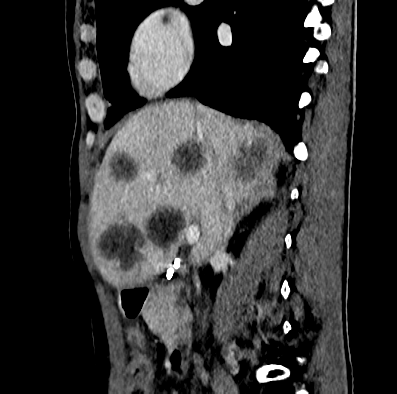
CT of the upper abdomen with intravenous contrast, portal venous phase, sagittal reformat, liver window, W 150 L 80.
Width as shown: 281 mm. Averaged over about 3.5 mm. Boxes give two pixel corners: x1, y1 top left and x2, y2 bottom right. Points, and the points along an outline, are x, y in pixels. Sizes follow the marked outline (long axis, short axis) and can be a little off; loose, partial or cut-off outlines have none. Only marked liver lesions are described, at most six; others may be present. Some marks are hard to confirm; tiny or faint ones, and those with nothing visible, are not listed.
Four marked liver lesions are seen on this plane. (1) Lobulated hypoattenuating, poorly enhancing mass lesion, 65 by 35 mm overall, in the liver, within x1=98 y1=206 x2=185 y2=270. (2) Hypoattenuating lesion, in the liver, at (252, 159). (3) 26 by 23 mm rounded hypoattenuating, poorly enhancing lesion in the liver, within x1=172 y1=140 x2=203 y2=175. (4) 24 by 20 mm rounded poorly enhancing, hypoattenuating focal lesion in the liver, within x1=109 y1=152 x2=137 y2=182. Lesion 1 is hypoattenuating to the liver parenchyma by about 50 HU (40 versus 90 HU). It could be a cluster of lesions or two adjacent lesions that have merged.